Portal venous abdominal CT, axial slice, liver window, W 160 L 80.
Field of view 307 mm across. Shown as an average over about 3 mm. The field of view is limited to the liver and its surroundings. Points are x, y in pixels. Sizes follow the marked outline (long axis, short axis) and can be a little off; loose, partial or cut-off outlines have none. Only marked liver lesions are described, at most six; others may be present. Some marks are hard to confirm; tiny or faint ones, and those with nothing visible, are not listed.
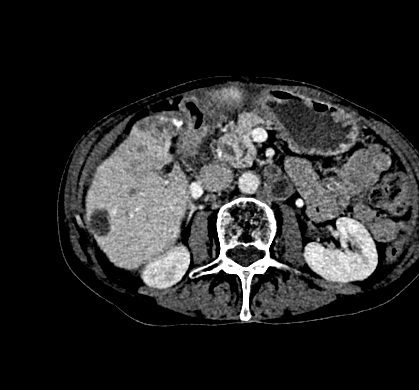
Findings: At least three marked liver lesions are seen on this slice. (1) Hypoattenuating lesion in the liver, at (159, 127). It is larger on the slices above. (2) Rounded hypoattenuating focal lesion, 20 by 17 mm, in the right liver lobe, at (99, 223). (3) Hypoattenuating lesion, in the right liver lobe, at (133, 191). It is larger on the slices below. Lesion 1's attenuation is about 75 HU; the adjacent liver is about 95 HU.
Impression: Multiple liver lesions. All are hypoattenuating to the liver.